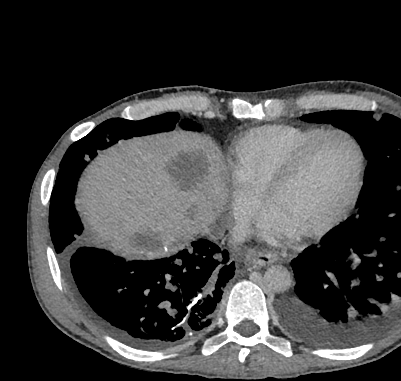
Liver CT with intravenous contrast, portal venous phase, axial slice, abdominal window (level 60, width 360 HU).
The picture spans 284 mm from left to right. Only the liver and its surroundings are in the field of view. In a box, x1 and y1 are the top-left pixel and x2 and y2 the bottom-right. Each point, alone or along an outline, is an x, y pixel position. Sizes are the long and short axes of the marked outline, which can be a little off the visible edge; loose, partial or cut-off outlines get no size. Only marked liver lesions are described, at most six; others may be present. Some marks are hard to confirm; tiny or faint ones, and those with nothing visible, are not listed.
{"findings": "One marked liver lesion appears as three separate parts on this slice. (1a) Round poorly enhancing, hypoattenuating part in the liver, at (188, 170). It is larger on the slices below. (1b) Oval hypoattenuating, poorly enhancing part in the right hepatic lobe, toward the back, at (148, 241). This slice passes near its upper end. (1c) Round hypoattenuating part, in the liver, at (193, 212). This slice passes near its upper end.", "appearance": "Part 1a measures about 35 HU against about 80 HU in the liver around it."}